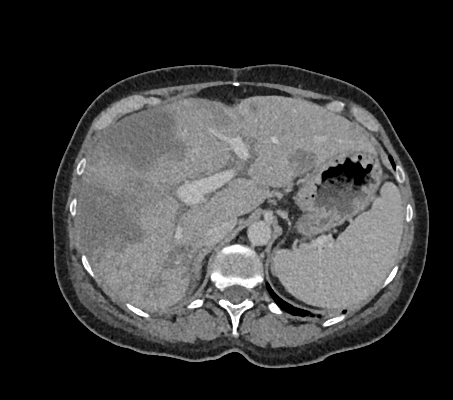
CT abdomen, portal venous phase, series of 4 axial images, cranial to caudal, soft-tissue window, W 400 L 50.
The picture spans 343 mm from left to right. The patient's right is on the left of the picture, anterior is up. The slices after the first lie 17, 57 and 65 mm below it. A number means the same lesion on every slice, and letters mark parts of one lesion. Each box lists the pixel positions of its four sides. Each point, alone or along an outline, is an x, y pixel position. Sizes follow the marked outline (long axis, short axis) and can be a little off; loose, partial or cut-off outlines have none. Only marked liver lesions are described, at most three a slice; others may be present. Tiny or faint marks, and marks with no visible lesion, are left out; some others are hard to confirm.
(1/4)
This slice shows six marked areas, which belong to five liver lesions. (1a) Large hypoattenuating, poorly enhancing part, mainly in the right lobe, at (109, 221). (1b) 28 by 18 mm ovoid poorly enhancing, hypoattenuating part mostly in the right hepatic lobe, within left=162, top=245, right=196, bottom=269. (2) Rounded poorly enhancing, hypoattenuating focal lesion, 22 by 19 mm, in the left hepatic lobe, within left=288, top=149, right=315, bottom=174. Part 1a's attenuation is about 35 HU; the adjacent liver is about 75 HU. It may consist of adjoining lesions.
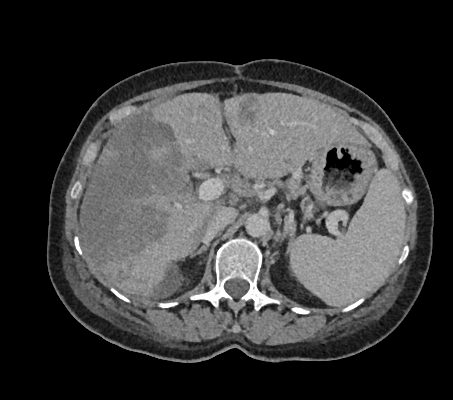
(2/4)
This slice shows at least two marked liver lesions. (1) Lobulated poorly enhancing, hypoattenuating lesion, 132 by 72 mm overall, mainly in the right lobe, within left=78, top=111, right=188, bottom=282. (3) Oval poorly enhancing, hypoattenuating lesion, 23 by 17 mm, in the left hepatic lobe, within left=238, top=95, right=259, bottom=123. Lesion 1 is hypoattenuating to the liver parenchyma by about 40 HU (35 versus 75 HU). It may consist of adjoining lesions.
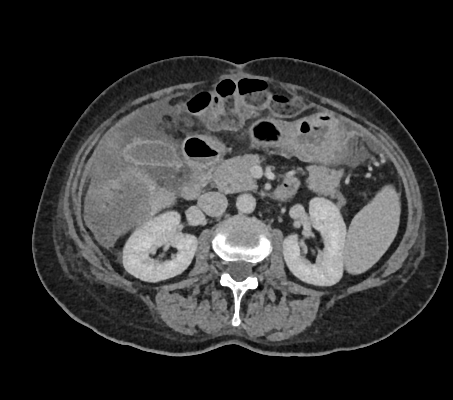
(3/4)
(1) A hypoattenuating lesion is seen in the right lobe, subcapsular. This slice passes near its lower end. It measures about 40 HU against about 65 HU in the liver around it. Position: (128, 204).
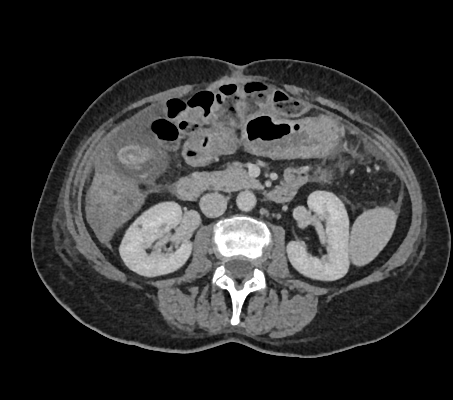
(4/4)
(1) There is a slightly hypoattenuating lesion in the right liver lobe, abutting the liver capsule. This slice passes near its lower end. It is hypoattenuating to the liver parenchyma by about 10 HU (45 versus 55 HU). Location on the image: (122, 203).
Conclusion: Marked liver lesions in both lobes; areas that are separate on one slice join above or below it.